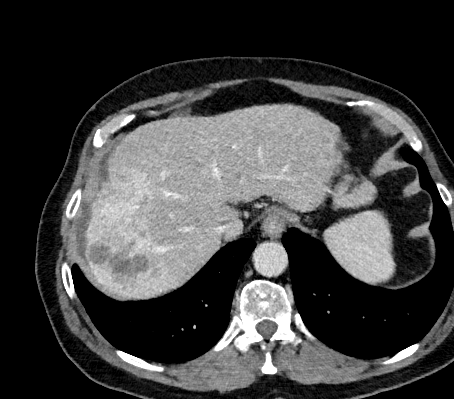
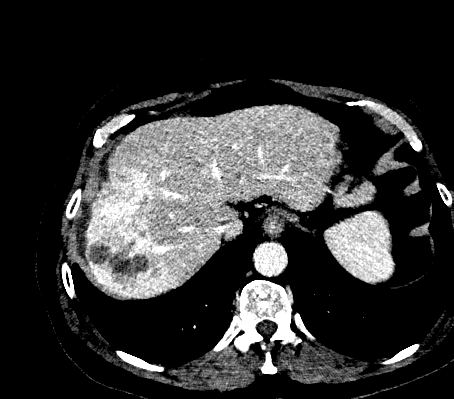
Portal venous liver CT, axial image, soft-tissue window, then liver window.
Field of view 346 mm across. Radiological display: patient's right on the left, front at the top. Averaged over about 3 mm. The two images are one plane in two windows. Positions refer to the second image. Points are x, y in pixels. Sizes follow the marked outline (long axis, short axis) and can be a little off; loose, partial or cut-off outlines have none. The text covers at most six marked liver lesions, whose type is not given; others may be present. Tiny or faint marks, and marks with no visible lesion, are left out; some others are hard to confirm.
There is a lobulated hypoattenuating, poorly enhancing lesion in the right lobe, toward the back, measuring about 48 by 23 mm overall. Its attenuation is about 60 HU; the adjacent liver is about 120 HU. It may consist of adjoining lesions.